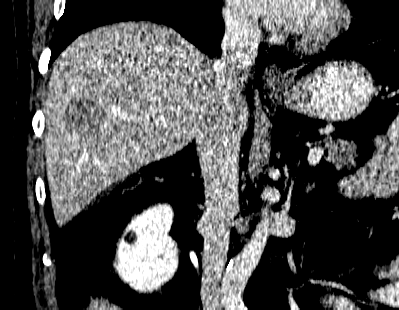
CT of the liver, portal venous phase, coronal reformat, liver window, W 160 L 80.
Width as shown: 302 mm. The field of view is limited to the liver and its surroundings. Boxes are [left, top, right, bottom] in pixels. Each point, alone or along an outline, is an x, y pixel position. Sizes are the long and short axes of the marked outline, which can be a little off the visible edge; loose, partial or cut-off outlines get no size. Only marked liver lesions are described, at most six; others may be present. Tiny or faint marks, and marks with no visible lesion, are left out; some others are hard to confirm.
{"findings": "This plane shows a round hypoattenuating mass lesion in the right hepatic lobe, about 3.3 x 3.0 cm.", "appearance": "It is hypoattenuating to the liver parenchyma by about 25 HU (75 versus 100 HU).", "position": "78,97 97,97 104,105 105,114 102,122 98,125 96,130 94,130 90,134 78,134 77,132 73,132 72,130 69,130 65,122 65,111 70,101 72,99 77,99.", "impression": "Round hypoattenuating mass lesion in the right hepatic lobe, 3.3 cm on this plane."}